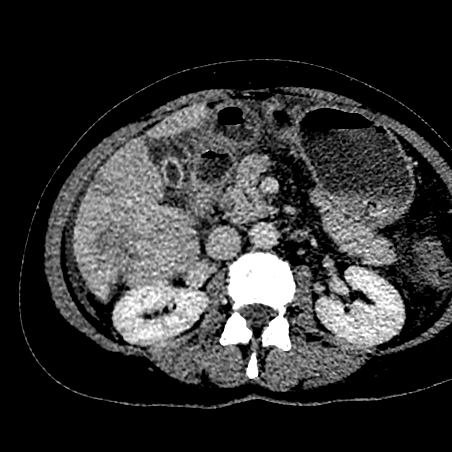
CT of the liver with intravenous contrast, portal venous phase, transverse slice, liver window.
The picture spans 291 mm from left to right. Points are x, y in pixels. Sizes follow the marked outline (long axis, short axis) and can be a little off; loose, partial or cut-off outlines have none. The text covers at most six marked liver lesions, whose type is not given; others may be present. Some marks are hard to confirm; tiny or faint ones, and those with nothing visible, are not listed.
This slice shows a hypoattenuating lesion in the right hepatic lobe. It is hypoattenuating to the liver parenchyma by about 20 HU (65 versus 85 HU). It lies at (119, 244).